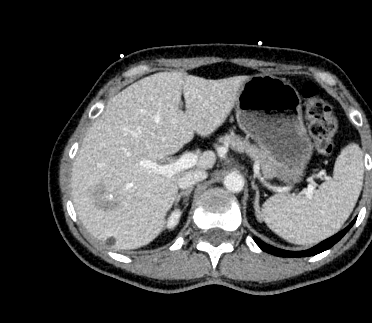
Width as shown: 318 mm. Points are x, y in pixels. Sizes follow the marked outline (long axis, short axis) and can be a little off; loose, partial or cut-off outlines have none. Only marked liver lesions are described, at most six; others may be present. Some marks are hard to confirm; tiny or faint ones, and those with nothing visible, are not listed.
Portal venous CT of the liver, axial image, soft-tissue window.
This slice shows two marked liver lesions. (1) Oval hypoattenuating lesion, 29 by 21 mm, in the right lobe, at (105, 199). (2) Hypoattenuating focal lesion, 9 mm, in the right liver lobe, toward the back, at (110, 242). Lesion 1's attenuation is about 100 HU; the adjacent liver is about 140 HU. It enhances unevenly, from about 75 to 155 HU.